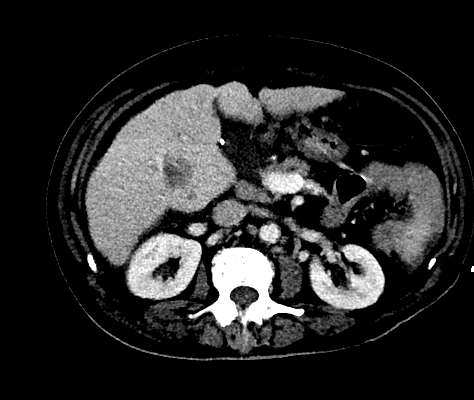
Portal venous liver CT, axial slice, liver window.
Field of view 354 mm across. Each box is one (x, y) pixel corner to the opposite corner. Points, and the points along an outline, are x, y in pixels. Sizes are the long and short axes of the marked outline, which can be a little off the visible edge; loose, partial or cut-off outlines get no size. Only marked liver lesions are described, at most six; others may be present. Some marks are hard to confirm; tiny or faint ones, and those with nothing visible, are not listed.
FINDINGS: Rounded hypoattenuating focal lesion in the liver, about 2.8 x 2.5 cm. It is hypoattenuating to the liver parenchyma by about 35 HU (70 versus 105 HU). Position: (162, 155) to (193, 188).
Conclusion: Rounded hypoattenuating focal lesion in the liver, 2.8 cm on this slice.